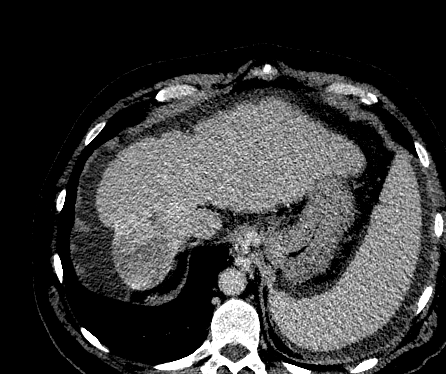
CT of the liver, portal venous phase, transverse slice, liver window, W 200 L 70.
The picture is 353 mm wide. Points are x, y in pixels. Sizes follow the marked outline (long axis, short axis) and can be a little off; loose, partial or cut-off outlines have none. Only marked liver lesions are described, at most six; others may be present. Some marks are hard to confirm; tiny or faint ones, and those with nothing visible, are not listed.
A hypoattenuating mass lesion is seen mainly in the right lobe. It is hypoattenuating to the liver parenchyma by about 25 HU (65 versus 90 HU). Location on the image: (142, 256).